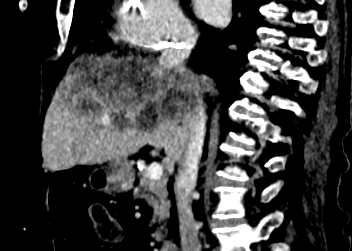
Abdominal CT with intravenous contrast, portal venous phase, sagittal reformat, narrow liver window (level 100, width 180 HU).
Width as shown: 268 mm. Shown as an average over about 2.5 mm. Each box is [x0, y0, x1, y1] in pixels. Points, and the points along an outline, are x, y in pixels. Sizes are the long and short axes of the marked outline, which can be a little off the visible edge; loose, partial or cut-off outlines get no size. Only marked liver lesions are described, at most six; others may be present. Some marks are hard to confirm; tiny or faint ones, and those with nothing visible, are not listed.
Findings: This plane shows a hypoattenuating mass mainly in the left lobe, about 100 by 60 mm. It measures about 70 HU against about 110 HU in the liver around it. It enhances unevenly, from about 40 to 95 HU. Its bounding box is [65, 54, 195, 132].
Conclusion: Hypoattenuating mass, 10.0 cm, mainly in the left lobe.